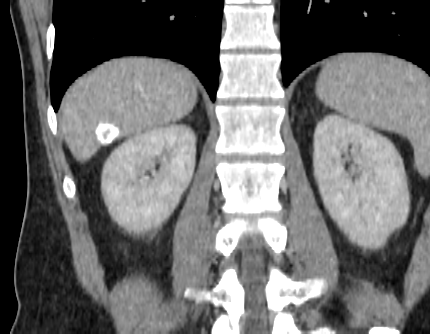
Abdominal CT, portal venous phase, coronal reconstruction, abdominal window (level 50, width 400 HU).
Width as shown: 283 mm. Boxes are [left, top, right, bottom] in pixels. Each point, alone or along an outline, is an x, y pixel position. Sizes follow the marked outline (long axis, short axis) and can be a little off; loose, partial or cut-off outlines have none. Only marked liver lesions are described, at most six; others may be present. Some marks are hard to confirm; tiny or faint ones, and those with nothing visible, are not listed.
- Findings: Round markedly hyperattenuating focal lesion in the right liver lobe, subcapsular, about 16 by 16 mm.
- Appearance: It contains markedly hyperattenuating material (over 300 HU) at (102, 127).
- Position: 98,124 113,124 118,131 117,139 114,139 113,142 109,143 109,145 101,145 96,136 96,127.
- Impression: Round markedly hyperattenuating focal lesion in the right liver lobe, 1.6 cm on this plane.